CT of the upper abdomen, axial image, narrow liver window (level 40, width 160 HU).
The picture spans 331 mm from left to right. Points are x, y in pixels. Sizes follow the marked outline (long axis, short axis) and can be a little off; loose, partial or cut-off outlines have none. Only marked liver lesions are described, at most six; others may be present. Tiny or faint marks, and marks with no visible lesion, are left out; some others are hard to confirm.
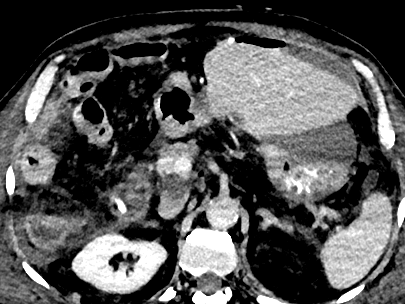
Lesion in the liver. It lies at (236, 121).